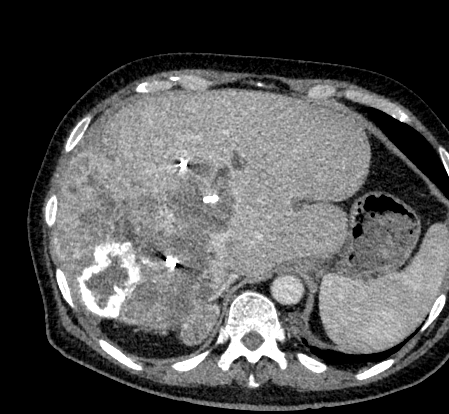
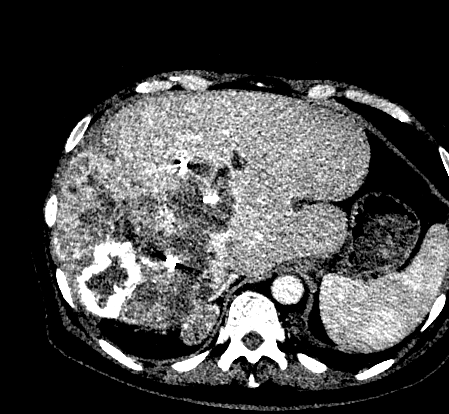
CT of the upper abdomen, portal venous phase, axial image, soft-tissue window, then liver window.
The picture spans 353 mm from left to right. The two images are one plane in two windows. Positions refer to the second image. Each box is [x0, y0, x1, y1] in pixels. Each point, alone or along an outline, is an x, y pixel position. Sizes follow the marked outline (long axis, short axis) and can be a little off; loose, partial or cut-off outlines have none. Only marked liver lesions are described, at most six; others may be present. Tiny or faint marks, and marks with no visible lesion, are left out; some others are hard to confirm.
This slice shows a large lobulated heterogeneous mass lesion mostly in the right hepatic lobe. It may consist of adjoining lesions. It contains markedly hyperattenuating material (over 300 HU) at (100, 256). Location on the image: (142, 262).